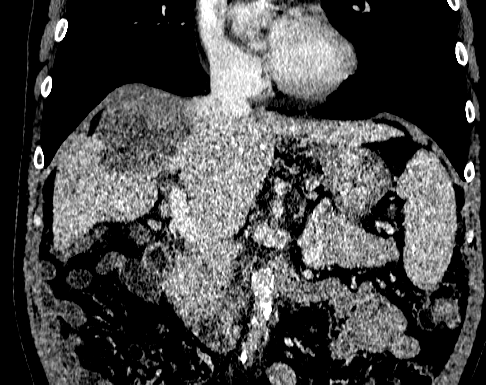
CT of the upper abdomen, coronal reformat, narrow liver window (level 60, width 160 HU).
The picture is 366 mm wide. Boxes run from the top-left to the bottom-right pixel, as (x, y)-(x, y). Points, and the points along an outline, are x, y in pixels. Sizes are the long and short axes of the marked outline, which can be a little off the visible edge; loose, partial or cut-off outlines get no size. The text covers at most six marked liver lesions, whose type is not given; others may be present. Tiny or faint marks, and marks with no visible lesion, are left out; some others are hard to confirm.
Hypoattenuating lesion in the right liver lobe, subcapsular, about 7.9 x 5.9 cm. It is hypoattenuating to the liver parenchyma by about 40 HU (40 versus 80 HU). Position: (97, 86)-(192, 174).